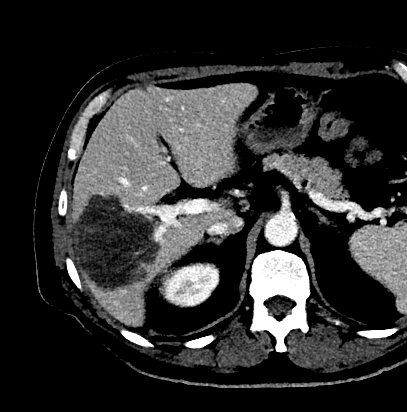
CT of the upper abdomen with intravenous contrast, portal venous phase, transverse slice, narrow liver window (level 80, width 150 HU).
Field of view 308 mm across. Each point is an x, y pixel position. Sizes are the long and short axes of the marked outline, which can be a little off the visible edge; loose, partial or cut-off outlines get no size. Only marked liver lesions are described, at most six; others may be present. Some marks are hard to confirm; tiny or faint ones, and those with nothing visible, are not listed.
FINDINGS: There is a rounded hypoattenuating mass in the right hepatic lobe, measuring about 74 x 67 mm. Its attenuation is about 30 HU; the adjacent liver is about 90 HU.
Summary: Rounded hypoattenuating mass, 7.4 cm, in the right hepatic lobe.